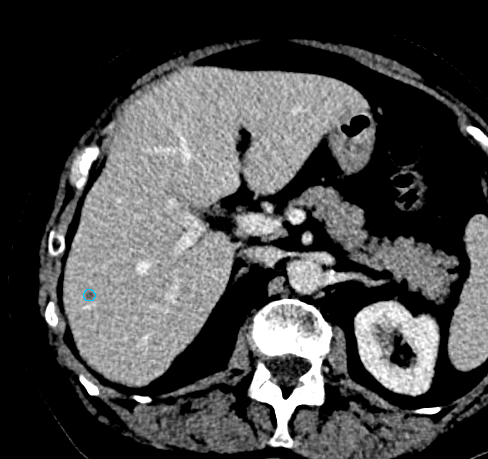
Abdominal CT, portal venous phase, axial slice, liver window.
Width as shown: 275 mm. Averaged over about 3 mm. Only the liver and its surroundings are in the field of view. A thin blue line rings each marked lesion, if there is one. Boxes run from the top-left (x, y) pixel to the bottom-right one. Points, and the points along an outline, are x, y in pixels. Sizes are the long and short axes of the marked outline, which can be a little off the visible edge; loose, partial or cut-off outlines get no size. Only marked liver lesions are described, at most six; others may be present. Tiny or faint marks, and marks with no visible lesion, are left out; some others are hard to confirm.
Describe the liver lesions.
This slice shows a hypoattenuating lesion in the right liver lobe, about 6 mm. It is too small to characterize.